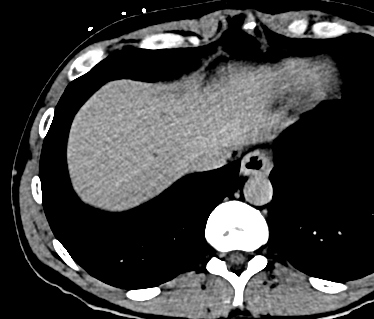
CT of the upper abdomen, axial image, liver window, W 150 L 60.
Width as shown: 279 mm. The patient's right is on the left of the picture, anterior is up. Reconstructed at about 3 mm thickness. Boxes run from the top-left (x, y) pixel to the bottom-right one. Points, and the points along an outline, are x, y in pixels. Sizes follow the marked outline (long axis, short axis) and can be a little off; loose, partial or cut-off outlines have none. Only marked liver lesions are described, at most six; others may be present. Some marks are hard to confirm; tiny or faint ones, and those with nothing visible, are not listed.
{"findings": "This slice shows a hypoattenuating lesion in the right hepatic lobe, about 0.4 cm. It is too small to characterize.", "position": "(153, 153) to (156, 156).", "impression": "Hypoattenuating lesion in the right hepatic lobe, 4 mm on this slice."}